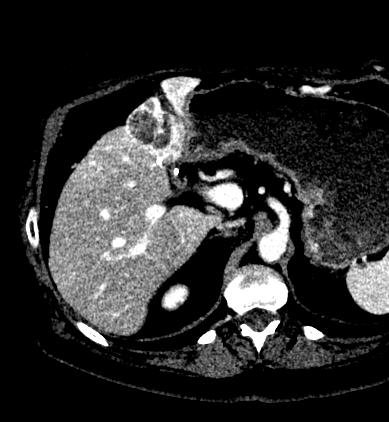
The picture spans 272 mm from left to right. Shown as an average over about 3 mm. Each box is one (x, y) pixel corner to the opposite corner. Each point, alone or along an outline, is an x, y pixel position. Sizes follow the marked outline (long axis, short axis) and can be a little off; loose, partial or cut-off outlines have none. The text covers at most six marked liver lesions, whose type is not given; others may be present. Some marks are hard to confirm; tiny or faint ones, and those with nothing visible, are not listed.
CT of the liver, transverse slice, liver window, W 180 L 90.
{"findings": "There is a hypoattenuating lesion in the liver, abutting the liver capsule, measuring about 33 x 28 mm.", "appearance": "It measures about 70 HU against about 125 HU in the liver around it. Its attenuation is heterogeneous, from about 40 to 150 HU.", "position": "Its outline runs through 150,102 152,103 153,110 155,112 163,111 172,120 169,141 165,146 159,148 150,143 143,143 139,141 132,134 129,126 129,118 131,114.", "impression": "Hypoattenuating lesion in the liver, 3.3 cm on this slice."}